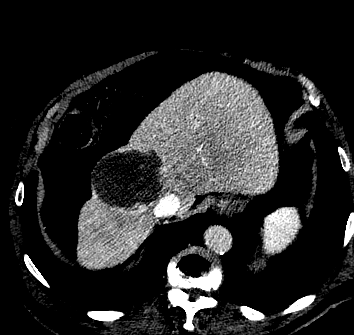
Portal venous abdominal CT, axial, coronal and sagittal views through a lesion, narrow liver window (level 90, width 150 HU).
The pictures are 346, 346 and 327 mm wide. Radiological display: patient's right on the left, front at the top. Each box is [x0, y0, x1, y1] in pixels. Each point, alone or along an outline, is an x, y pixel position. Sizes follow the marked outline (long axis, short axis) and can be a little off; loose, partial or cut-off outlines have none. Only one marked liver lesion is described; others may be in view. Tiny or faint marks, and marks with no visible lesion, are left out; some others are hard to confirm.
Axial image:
Hypoattenuating focal lesion in the liver, subcapsular, about 72 x 57 mm. It is hypoattenuating to the liver parenchyma by about 75 HU (20 versus 95 HU). It lies within [92, 150, 161, 207].
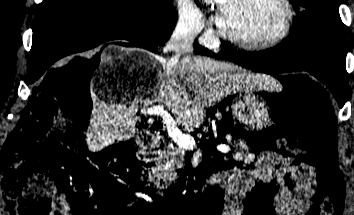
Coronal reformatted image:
72 x 61 mm. Location on the image: [92, 46, 162, 105].
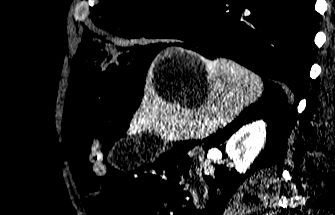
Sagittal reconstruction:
66 x 55 mm. It lies within [152, 48, 208, 110].
Summary: The lesion spans 69 mm transverse, 59 mm anteroposterior and 64 mm craniocaudal, volume about 120 mL.